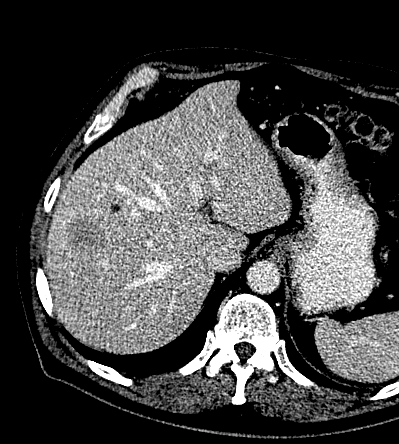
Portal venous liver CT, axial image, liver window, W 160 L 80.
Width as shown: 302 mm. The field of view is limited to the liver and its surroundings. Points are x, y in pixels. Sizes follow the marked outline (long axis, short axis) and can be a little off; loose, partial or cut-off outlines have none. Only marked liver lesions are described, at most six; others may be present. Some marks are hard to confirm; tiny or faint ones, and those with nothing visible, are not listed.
{"findings": "Two marked liver lesions are seen on this slice. (1) 31 by 24 mm hypoattenuating lesion in the right liver lobe, at (84, 235). (2) 6 mm hypoattenuating lesion in the right liver lobe, at (115, 208). Lesion 2 is too small to characterize.", "appearance": "Lesion 1 measures about 80 HU against about 100 HU in the liver around it.", "impression": "Multiple liver lesions in the right lobe, up to 3.1 cm here."}